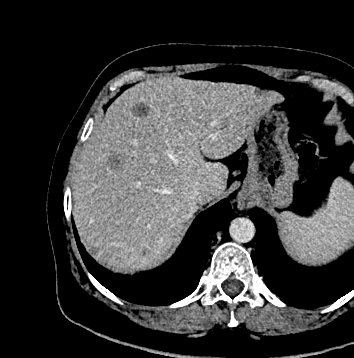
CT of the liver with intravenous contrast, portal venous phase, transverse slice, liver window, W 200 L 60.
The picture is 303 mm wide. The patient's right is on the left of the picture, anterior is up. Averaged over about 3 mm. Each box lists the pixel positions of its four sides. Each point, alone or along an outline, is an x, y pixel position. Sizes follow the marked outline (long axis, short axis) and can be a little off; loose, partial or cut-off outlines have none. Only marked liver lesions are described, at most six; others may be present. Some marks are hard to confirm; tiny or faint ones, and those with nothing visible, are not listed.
Three focal liver lesions are marked on this slice. (1) 15 x 14 mm hypoattenuating focal lesion in the right hepatic lobe, within left=108, top=153, right=122, bottom=169. (2) 16 x 12 mm hypoattenuating, poorly enhancing focal lesion in the liver, within left=132, top=103, right=149, bottom=116. (3) Hypoattenuating lesion, 9 x 7 mm, in the left liver lobe, abutting the liver capsule, within left=256, top=88, right=264, bottom=96. Lesion 3 is too small to characterize. Lesion 1's attenuation is about 50 HU; the adjacent liver is about 75 HU.